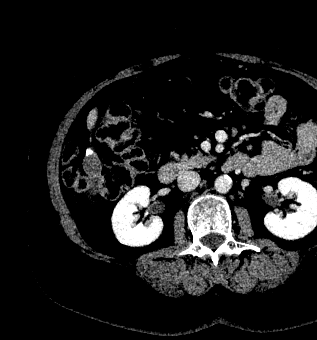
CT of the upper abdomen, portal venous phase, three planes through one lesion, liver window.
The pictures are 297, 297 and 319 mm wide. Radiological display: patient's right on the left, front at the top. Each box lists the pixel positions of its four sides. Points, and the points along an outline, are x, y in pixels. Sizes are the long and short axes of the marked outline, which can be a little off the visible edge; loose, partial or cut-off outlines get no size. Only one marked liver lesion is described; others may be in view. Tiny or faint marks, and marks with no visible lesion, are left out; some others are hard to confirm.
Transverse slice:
There is a lesion in the right hepatic lobe, measuring about 22 x 17 mm. Its bounding box is left=84, top=154, right=101, bottom=176.
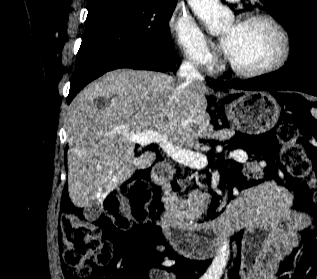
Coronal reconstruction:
25 x 18 mm. Its bounding box is left=84, top=197, right=101, bottom=221.
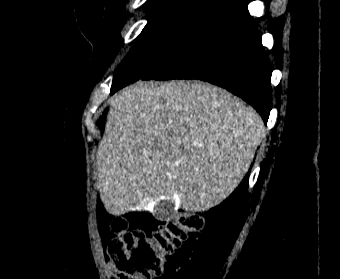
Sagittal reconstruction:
26 x 23 mm. It lies within left=154, top=197, right=177, bottom=221.
Conclusion: The lesion has a longest axial diameter of 22 mm over all slices, spans 23 mm from top to bottom and holds about 4.4 mL.